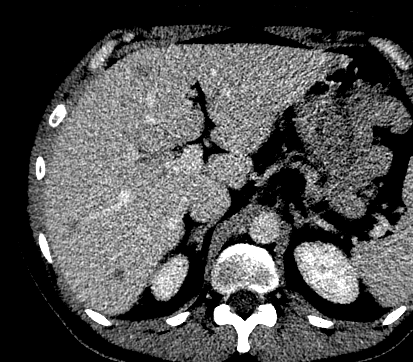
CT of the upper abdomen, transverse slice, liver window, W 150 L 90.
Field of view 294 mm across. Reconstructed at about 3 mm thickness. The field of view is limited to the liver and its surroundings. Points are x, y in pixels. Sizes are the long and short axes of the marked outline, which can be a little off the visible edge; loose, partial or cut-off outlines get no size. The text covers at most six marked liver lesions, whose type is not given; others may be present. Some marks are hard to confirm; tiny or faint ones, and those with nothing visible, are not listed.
At least two marked liver lesions are seen on this slice. (1) 0.9 cm hypoattenuating lesion in the right hepatic lobe, posteriorly, at (119, 274). (2) Hypoattenuating lesion in the right lobe, at (73, 225). This slice passes near its lower end. Lesion 1 is too small to characterize.